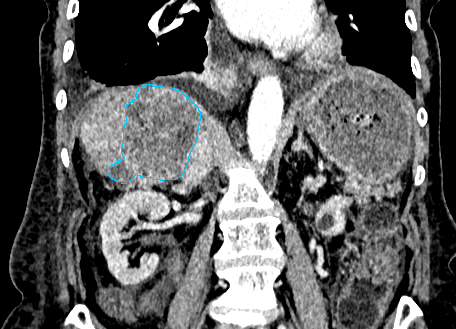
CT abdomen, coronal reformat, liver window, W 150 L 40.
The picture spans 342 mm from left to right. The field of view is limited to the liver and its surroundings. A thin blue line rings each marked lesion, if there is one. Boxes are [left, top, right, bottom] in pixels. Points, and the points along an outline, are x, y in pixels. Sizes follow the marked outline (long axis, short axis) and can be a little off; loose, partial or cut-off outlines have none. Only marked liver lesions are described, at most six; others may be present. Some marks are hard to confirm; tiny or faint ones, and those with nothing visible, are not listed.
Description: A slightly hypoattenuating mass lesion is seen in the right lobe; it measures about 83 by 66 mm on this plane. Its attenuation is about 45 HU; the adjacent liver is about 60 HU.
IMPRESSION: Slightly hypoattenuating mass lesion in the right lobe, 8.3 cm on this plane.